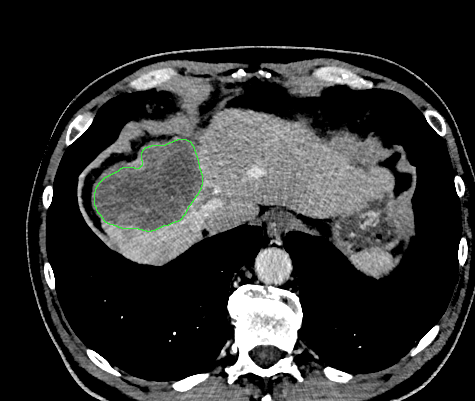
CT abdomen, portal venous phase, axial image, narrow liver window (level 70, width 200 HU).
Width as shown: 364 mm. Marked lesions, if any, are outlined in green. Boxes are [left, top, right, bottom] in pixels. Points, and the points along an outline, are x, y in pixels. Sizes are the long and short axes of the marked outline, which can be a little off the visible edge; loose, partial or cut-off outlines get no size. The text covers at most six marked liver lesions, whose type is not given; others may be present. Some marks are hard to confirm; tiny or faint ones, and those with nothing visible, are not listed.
A poorly enhancing, hypoattenuating lesion is seen mostly in the right hepatic lobe; it measures about 88 x 56 mm on this slice. It is hypoattenuating to the liver parenchyma by about 40 HU (50 versus 90 HU).